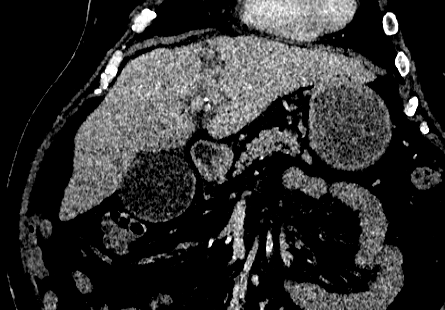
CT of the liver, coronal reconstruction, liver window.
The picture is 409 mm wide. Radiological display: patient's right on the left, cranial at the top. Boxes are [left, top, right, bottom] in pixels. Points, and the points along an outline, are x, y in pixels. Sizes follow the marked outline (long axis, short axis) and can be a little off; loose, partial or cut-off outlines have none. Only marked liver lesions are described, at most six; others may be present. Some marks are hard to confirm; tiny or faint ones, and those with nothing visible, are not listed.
FINDINGS: Focal lesion in the liver. Position: (210, 58).
IMPRESSION: Focal lesion in the liver.